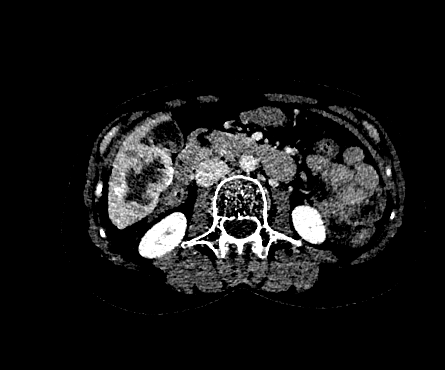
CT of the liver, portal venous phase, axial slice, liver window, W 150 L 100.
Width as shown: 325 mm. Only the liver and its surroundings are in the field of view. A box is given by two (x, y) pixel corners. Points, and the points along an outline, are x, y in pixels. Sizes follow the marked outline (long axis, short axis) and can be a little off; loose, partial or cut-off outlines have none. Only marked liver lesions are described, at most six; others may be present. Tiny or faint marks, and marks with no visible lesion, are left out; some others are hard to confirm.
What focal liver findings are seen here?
This slice shows a hypoattenuating lesion in the right liver lobe, about 51 by 37 mm.
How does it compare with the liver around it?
It measures about 80 HU against about 115 HU in the liver around it. It enhances only in part, measuring from about 30 to 135 HU.
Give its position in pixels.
Position: (122, 150)-(171, 215).